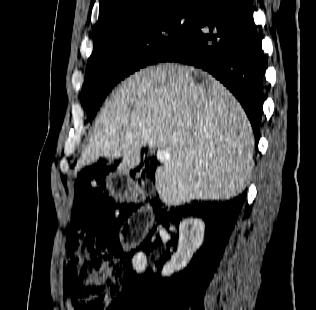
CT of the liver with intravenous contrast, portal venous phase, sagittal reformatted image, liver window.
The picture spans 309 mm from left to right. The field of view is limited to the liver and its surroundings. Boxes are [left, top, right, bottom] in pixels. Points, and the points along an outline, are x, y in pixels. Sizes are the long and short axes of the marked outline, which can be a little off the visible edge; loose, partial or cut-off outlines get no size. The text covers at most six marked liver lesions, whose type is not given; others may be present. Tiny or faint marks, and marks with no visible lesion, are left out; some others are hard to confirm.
On this image: This plane shows two marked liver lesions. (1) Lobulated hypoattenuating, poorly enhancing lesion, in the right hepatic lobe, subcapsular, at (199, 77). (2) Hypoattenuating lesion, 8 by 6 mm, in the liver, within [128, 104, 134, 110]. At this size, lesion 2 is too small to characterize. Lesion 1's attenuation is about 50 HU; the adjacent liver is about 85 HU. Its outline is notched, as when neighboring lesions touch.
Impression: Two liver lesions on this plane.